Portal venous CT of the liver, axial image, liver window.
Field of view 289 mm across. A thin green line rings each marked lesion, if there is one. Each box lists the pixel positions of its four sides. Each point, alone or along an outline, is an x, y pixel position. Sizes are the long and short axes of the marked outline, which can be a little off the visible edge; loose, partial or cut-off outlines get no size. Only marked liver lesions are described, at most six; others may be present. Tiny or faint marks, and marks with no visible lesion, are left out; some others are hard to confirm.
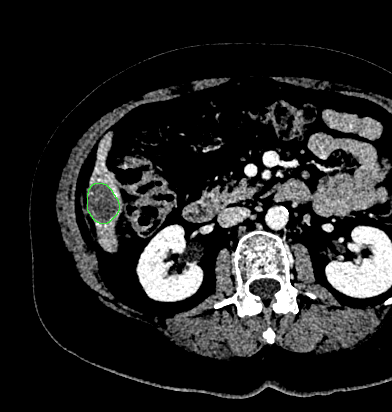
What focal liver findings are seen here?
An ovoid mass lesion is seen in the right hepatic lobe, subcapsular; it measures about 3.0 x 2.3 cm on this slice.